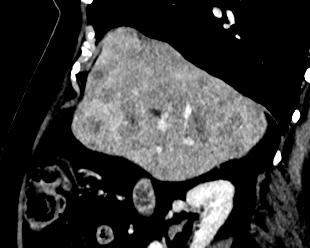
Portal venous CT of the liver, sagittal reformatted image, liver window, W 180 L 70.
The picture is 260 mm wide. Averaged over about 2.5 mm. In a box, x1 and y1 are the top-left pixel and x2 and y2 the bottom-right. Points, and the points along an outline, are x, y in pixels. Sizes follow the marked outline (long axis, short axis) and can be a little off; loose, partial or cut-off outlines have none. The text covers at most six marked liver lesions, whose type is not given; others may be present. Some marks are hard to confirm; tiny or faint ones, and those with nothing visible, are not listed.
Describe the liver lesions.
This plane shows at least four marked areas that join into one lesion outside it. (1a) Large faintly hypoattenuating part, in the liver, at (101, 87). (1b) Large mildly hypoattenuating part in the right hepatic lobe, toward the back, at (220, 120). (1c) Mildly hypoattenuating part, in the liver, at (90, 128). (1d) 12 x 10 mm hypoattenuating part in the right liver lobe, within x1=196 y1=75 x2=209 y2=86.
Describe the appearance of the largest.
Part 1a measures about 80 HU against about 95 HU in the liver around it. It may consist of adjoining lesions.